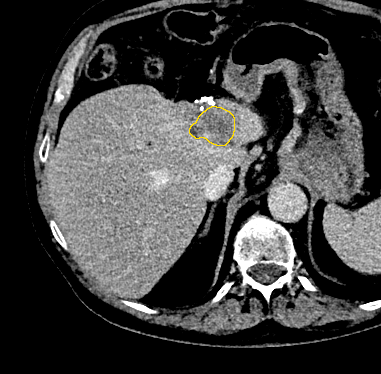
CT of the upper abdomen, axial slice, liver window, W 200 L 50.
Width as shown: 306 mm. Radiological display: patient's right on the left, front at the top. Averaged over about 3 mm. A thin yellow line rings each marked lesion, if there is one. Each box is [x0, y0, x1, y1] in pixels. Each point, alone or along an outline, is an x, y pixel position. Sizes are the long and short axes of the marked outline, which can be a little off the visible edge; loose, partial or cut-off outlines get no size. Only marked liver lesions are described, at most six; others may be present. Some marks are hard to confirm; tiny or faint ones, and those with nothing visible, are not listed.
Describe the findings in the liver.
A hypoattenuating mass lesion is seen in the liver; it measures about 37 by 32 mm on this slice.
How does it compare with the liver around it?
It measures about 50 HU against about 80 HU in the liver around it.